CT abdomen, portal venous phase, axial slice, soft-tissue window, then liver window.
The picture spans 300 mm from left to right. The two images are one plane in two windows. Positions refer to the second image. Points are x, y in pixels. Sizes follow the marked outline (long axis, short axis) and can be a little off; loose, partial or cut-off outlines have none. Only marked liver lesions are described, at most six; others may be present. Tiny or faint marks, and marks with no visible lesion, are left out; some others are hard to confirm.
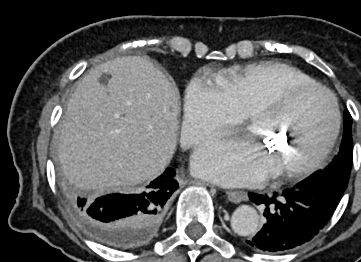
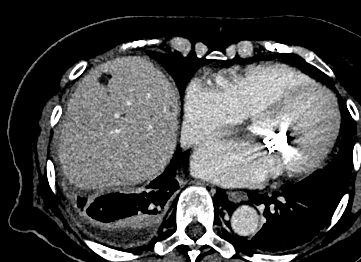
Findings: There is a hypoattenuating lesion in the liver, measuring about 11 x 10 mm. Its attenuation is about 5 HU; the adjacent liver is about 90 HU. It is well defined. Position: (104, 79).
Summary: Hypoattenuating lesion in the liver, 1.1 cm on this slice.